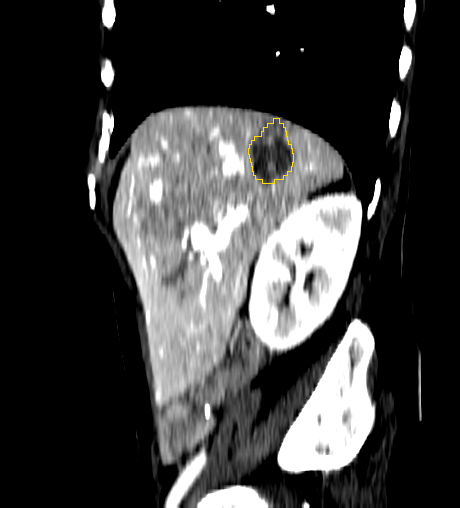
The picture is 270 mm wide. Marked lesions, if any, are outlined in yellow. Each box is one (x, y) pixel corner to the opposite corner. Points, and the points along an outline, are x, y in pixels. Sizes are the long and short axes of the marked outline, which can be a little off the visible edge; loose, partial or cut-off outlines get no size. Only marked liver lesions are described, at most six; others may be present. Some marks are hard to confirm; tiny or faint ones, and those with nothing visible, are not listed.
CT of the upper abdomen, sagittal reconstruction, liver window.
Description: There is an oval hypoattenuating lesion in the right hepatic lobe, measuring about 38 x 26 mm. Its attenuation is about 65 HU; the adjacent liver is about 125 HU.
Impression: Oval hypoattenuating lesion in the right hepatic lobe, 3.8 cm on this plane.